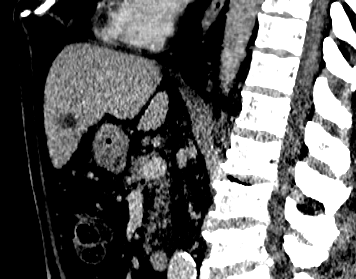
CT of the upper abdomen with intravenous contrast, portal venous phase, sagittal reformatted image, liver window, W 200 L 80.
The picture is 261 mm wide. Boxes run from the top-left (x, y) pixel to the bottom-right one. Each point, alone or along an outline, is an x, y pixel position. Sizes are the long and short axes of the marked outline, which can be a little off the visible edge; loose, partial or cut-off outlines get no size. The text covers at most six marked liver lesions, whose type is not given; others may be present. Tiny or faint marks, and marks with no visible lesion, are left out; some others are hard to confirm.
This plane shows a rounded hypoattenuating focal lesion in the left liver lobe, about 14 x 13 mm. It is hypoattenuating to the liver parenchyma by about 70 HU (15 versus 85 HU). Its edge follows 66,113 73,114 75,118 74,127 60,127 58,118 61,114.